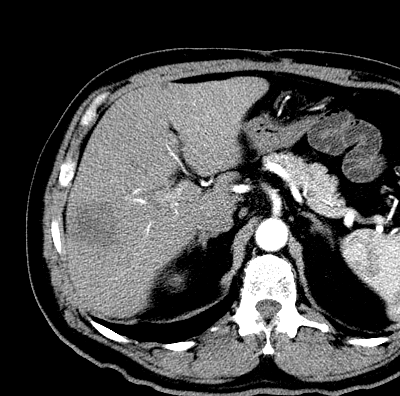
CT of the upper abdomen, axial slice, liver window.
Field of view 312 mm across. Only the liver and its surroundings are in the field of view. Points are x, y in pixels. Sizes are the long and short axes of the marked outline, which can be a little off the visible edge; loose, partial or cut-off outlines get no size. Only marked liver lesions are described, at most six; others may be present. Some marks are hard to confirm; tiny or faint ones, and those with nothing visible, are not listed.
{"findings": "This slice shows a rounded faintly hypoattenuating lesion in the right liver lobe, about 4.2 x 4.0 cm.", "appearance": "Its attenuation is about 45 HU; the adjacent liver is about 60 HU.", "impression": "Rounded faintly hypoattenuating lesion, 4.2 cm, in the right liver lobe."}